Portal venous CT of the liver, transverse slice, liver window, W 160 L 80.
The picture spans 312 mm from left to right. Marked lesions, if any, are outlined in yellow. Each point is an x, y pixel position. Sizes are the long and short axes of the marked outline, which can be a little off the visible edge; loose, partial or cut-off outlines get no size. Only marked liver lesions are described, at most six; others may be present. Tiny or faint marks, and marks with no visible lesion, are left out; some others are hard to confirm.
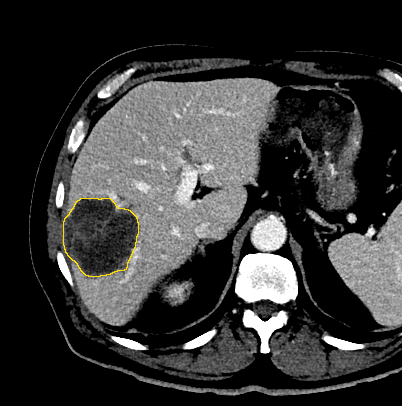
Hypoattenuating lesion in the right lobe, about 6.4 x 5.9 cm. It is hypoattenuating to the liver parenchyma by about 60 HU (30 versus 90 HU).